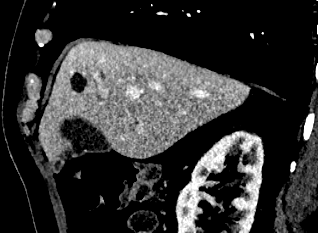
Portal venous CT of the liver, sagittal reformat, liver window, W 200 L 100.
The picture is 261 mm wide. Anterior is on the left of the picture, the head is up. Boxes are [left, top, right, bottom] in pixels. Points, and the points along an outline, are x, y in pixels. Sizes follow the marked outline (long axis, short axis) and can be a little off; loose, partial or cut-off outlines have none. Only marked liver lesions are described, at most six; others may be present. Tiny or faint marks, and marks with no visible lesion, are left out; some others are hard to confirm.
FINDINGS: This plane shows an oval hypoattenuating focal lesion in the liver, about 17 x 12 mm. It measures about 5 HU against about 120 HU in the liver around it. It is well defined. Outline: 74,73 81,74 85,79 85,86 80,92 77,92 72,87 71,78.
Conclusion: Oval hypoattenuating focal lesion, 1.7 cm, in the liver.